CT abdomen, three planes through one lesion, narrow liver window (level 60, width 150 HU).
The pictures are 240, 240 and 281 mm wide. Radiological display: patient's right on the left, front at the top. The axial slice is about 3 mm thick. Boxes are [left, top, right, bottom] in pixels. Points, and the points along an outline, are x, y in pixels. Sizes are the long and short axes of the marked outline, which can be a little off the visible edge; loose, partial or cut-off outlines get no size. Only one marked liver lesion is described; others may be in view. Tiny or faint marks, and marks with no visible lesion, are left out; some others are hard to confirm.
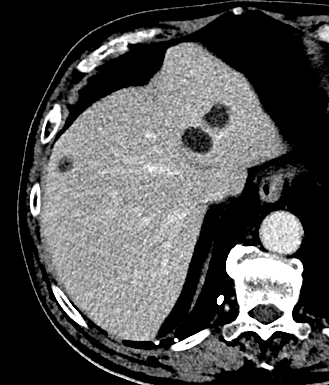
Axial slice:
An oval hypoattenuating lesion is seen in the liver; it measures about 23 x 17 mm on this slice. Its attenuation is about 5 HU; the adjacent liver is about 80 HU. It is well circumscribed. Its edge follows 188,128 198,128 208,134 211,139 211,147 209,150 206,152 198,152 193,151 184,145 182,141 182,135.
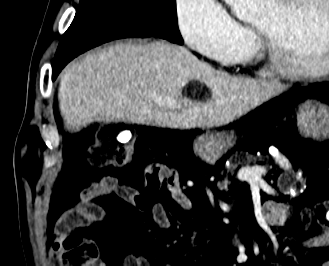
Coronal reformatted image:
22 x 17 mm. Its edge follows 191,79 198,79 208,86 211,92 211,98 207,102 192,102 191,100 183,96 182,89.
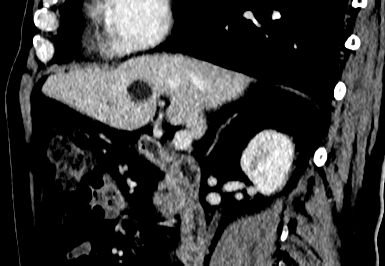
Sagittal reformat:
19 x 18 mm. Outline: 135,79 142,79 150,86 150,98 145,100 144,102 134,102 129,96 128,86.
Impression: The lesion spans 23 mm transverse, 18 mm anteroposterior and 18 mm craniocaudal, volume about 3.7 mL.